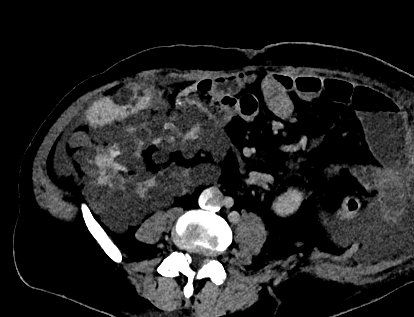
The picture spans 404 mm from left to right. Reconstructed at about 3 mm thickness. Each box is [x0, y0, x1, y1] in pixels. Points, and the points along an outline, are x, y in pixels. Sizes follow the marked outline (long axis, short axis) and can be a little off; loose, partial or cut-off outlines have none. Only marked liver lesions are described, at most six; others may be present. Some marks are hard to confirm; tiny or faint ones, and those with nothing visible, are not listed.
Liver CT with intravenous contrast, portal venous phase, transverse slice, liver window.
A hypoattenuating focal lesion is seen in the liver. This slice passes near its lower end. It measures about 20 HU against about 75 HU in the liver around it. Position: (129, 95).